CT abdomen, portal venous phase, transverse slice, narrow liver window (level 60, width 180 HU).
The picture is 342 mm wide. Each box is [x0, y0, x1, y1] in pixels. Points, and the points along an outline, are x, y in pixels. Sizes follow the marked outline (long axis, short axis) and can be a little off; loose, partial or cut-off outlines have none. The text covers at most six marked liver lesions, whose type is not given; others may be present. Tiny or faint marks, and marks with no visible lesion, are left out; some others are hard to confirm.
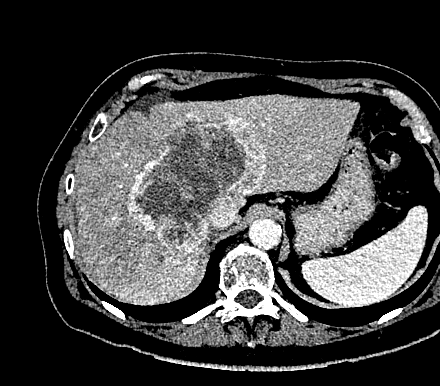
- Findings: Large lobulated hypoattenuating mass lesion in the liver.
- Appearance: It measures about 45 HU against about 80 HU in the liver around it. It enhances only in part, measuring from about 15 to 95 HU. Its outline is notched, as when neighboring lesions touch.
- Position: (202, 166).
- Impression: Large lobulated hypoattenuating mass lesion in the liver on this slice.